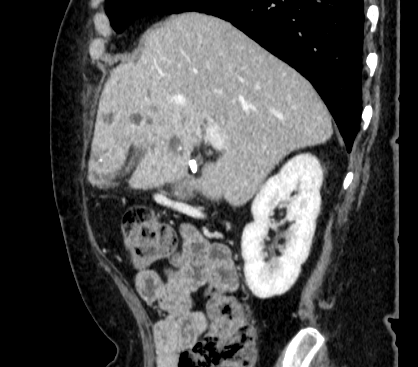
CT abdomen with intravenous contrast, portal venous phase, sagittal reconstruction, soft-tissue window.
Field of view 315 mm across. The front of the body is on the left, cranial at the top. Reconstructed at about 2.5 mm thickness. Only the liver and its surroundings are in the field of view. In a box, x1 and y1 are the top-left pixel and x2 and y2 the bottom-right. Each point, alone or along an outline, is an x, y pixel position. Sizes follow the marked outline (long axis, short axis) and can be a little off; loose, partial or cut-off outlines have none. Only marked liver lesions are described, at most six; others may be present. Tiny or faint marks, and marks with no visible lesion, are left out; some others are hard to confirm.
This plane shows at least three marked liver lesions. (1) 1.4 x 1.1 cm oval hypoattenuating, poorly enhancing focal lesion in the right liver lobe, within x1=168 y1=137 x2=182 y2=154. (2) 1.0 x 1.0 cm rounded hypoattenuating, poorly enhancing lesion in the liver, within x1=101 y1=111 x2=113 y2=122. (3) 1.0 x 0.9 cm rounded hypoattenuating lesion in the liver, within x1=130 y1=114 x2=141 y2=124. Lesion 1 is hypoattenuating to the liver parenchyma by about 70 HU (50 versus 120 HU).